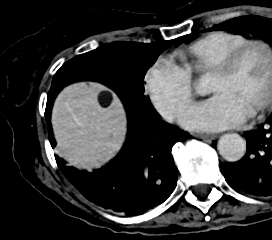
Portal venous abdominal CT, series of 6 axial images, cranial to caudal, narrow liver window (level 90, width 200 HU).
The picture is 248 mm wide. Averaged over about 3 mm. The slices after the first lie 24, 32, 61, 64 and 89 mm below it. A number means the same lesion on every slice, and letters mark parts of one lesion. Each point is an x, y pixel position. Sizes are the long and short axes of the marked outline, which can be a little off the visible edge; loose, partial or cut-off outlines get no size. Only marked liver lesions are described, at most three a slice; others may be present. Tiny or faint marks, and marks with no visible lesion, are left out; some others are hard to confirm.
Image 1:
Two focal liver lesions are marked on this slice. (1) 16 by 14 mm round hypoattenuating lesion in the right hepatic lobe, at (105, 98). (2) Hypoattenuating lesion, 3 mm, in the right lobe, toward the front, at (87, 83). At this size, lesion 2 is too small to characterize. Lesion 1 is hypoattenuating to the liver parenchyma by about 105 HU (5 versus 110 HU). Its margin is well defined.
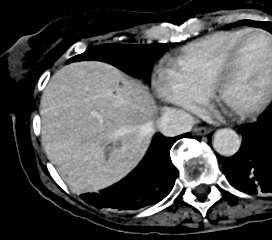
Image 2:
Three marked liver lesions are seen on this slice. (3) Hypoattenuating lesion, 20 by 12 mm, in the right liver lobe, at (107, 147). (4) 5 mm hypoattenuating lesion in the right liver lobe, anteriorly, at (120, 83). (5) Hypoattenuating lesion, 3 mm, in the right hepatic lobe, at (114, 92). Lesions 4 and 5 are too small to characterize. Lesion 3 measures about 85 HU against about 115 HU in the liver around it.
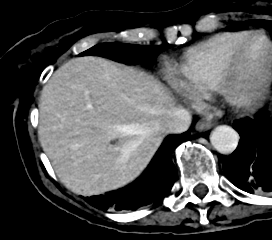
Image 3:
(3) Hypoattenuating lesion in the right lobe. It is larger on the slices above. It lies at (115, 141).
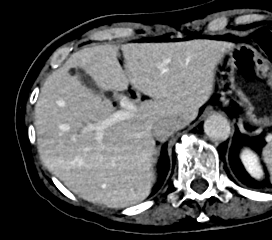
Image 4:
(6) Hypoattenuating lesion in the right liver lobe, toward the front, about 6 mm. At this size it is too small to characterize. Position: (71, 71).
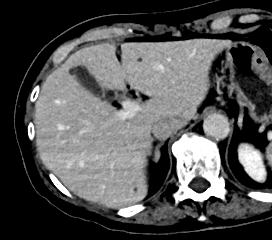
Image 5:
This slice shows at least two marked liver lesions. (7) 6 mm hypoattenuating lesion in the liver, at (139, 59). (8) Hypoattenuating lesion, 5 mm, in the right liver lobe, toward the back, at (135, 189). At this size, both are too small to characterize.
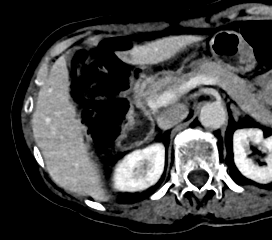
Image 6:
(9) A hypoattenuating focal lesion is seen in the liver; it measures about 8 by 6 mm on this slice. It is too small to characterize. It lies at (128, 56).
Conclusion: More than 15 liver lesions are marked in the scan.